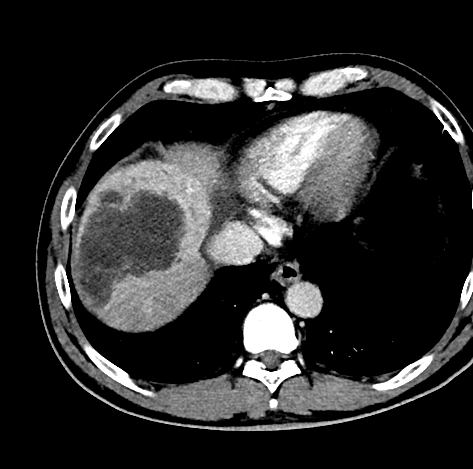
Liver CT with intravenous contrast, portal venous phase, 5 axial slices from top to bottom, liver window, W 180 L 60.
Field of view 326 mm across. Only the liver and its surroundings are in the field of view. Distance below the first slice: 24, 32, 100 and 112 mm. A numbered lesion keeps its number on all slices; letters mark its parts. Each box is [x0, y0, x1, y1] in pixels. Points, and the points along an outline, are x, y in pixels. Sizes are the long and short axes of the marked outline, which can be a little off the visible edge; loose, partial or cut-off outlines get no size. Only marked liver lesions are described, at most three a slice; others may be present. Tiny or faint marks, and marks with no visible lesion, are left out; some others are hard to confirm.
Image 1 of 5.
(1) A hypoattenuating lesion is seen mainly in the right lobe; it measures about 8.9 x 6.9 cm on this slice. Its attenuation is about 20 HU; the adjacent liver is about 85 HU. It is well defined. It lies within [76, 190, 184, 301].
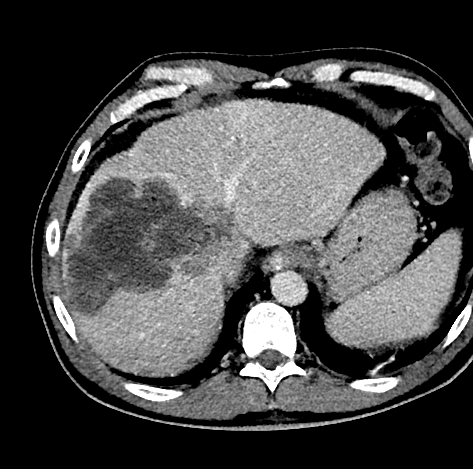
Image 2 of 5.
(1) There is a hypoattenuating mass lesion mainly in the right lobe, measuring about 12.8 x 8.3 cm. Its attenuation is about 30 HU; the adjacent liver is about 85 HU. It lies within [67, 178, 233, 315].
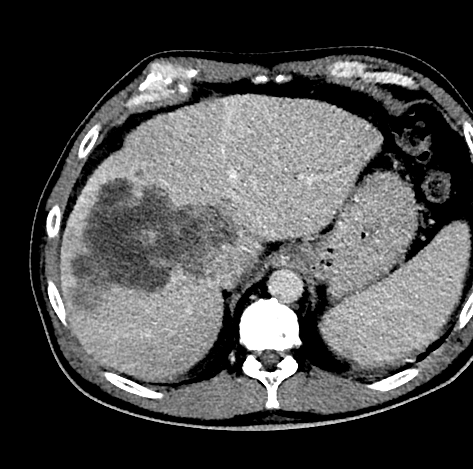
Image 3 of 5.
(1) There is a lobulated hypoattenuating, poorly enhancing lesion mostly in the right hepatic lobe, measuring about 12.5 x 8.2 cm overall. It measures about 35 HU against about 85 HU in the liver around it. Its outline is notched, as when neighboring lesions touch. Its bounding box is [71, 179, 238, 309].
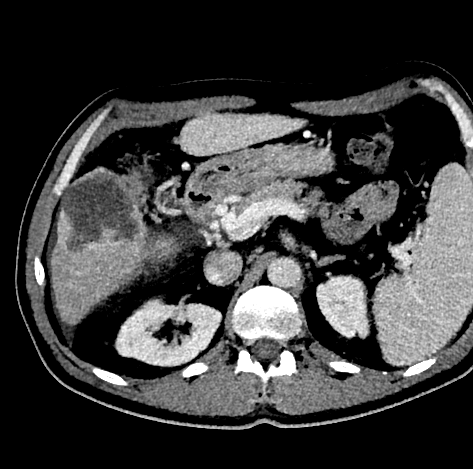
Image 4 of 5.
(1) A large hypoattenuating mass lesion is seen in the right hepatic lobe. It is larger on the slices above. Its attenuation is about 30 HU; the adjacent liver is about 75 HU. It lies at (100, 205).
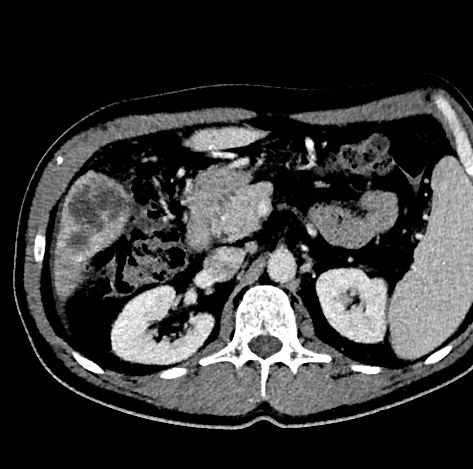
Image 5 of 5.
(1) A lobulated poorly enhancing, hypoattenuating lesion is seen in the right liver lobe. This slice passes near its lower end. It is hypoattenuating to the liver parenchyma by about 40 HU (35 versus 75 HU). Its outline is notched, as when neighboring lesions touch. Location on the image: (94, 207).
Impression: These slices show one marked liver lesion in the right lobe. It has a longest axial diameter of 132 mm over all slices, spans 146 mm from top to bottom and holds about 530 mL.